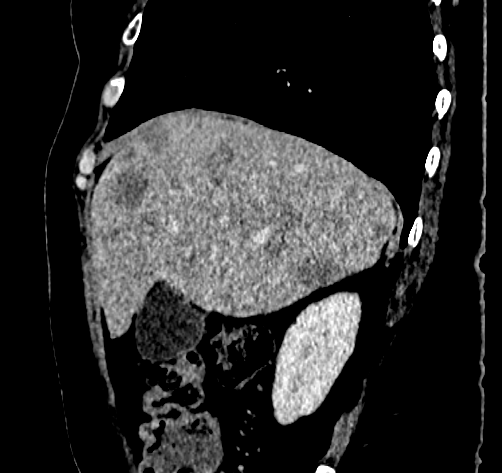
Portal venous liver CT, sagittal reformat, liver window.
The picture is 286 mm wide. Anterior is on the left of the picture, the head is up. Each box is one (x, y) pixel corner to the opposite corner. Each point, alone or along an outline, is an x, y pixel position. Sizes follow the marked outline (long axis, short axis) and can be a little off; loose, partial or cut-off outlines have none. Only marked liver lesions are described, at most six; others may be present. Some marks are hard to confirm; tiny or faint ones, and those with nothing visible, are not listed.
This plane shows at least eight marked areas, which belong to at least six liver lesions. (1a) 29 x 21 mm oval hypoattenuating part in the liver, within (112, 163) to (149, 208). (2) Hypoattenuating lesion, 24 x 18 mm, in the right hepatic lobe, abutting the liver capsule, within (297, 256) to (337, 288). (1b) Mildly hypoattenuating part, 24 x 14 mm, in the right lobe, within (205, 146) to (232, 185). (1c) Rounded faintly hypoattenuating part, 19 x 18 mm, in the liver, subcapsular, within (137, 123) to (166, 155). (3) Faintly hypoattenuating lesion, in the right hepatic lobe, at (151, 222). (4) Hypoattenuating focal lesion, in the right hepatic lobe, at (289, 218). Part 1a is hypoattenuating to the liver parenchyma by about 25 HU (55 versus 80 HU).